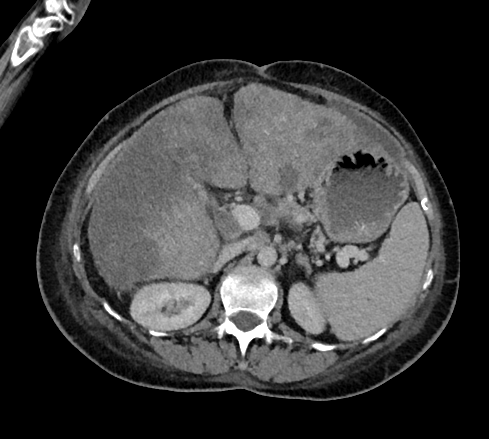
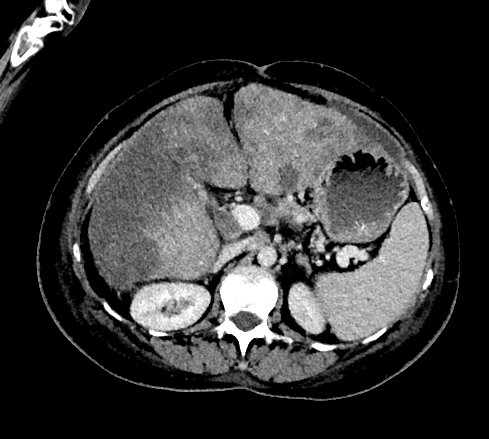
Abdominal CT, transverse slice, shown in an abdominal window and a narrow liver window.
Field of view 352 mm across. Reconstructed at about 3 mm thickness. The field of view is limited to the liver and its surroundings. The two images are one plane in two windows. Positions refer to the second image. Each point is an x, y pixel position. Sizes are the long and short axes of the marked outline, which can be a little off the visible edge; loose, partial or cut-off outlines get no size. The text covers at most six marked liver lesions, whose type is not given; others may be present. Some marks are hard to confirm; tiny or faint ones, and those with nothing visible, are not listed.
FINDINGS: This slice shows at least four marked liver lesions. (1) Large lobulated hypoattenuating lesion, mainly in the right lobe, abutting the liver capsule, at (125, 250). (2) Hypoattenuating lesion, in the left hepatic lobe, at (324, 130). (3) Hypoattenuating lesion, 19 by 14 mm, in the left lobe, at (288, 176). (4) Hypoattenuating lesion, in the left liver lobe, at (366, 139). Lesion 1 is hypoattenuating to the liver parenchyma by about 30 HU (25 versus 55 HU). It could be a cluster of lesions or two adjacent lesions that have merged.
Conclusion: Multiple liver lesions in both lobes. All are hypoattenuating to the liver.